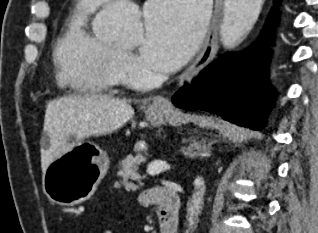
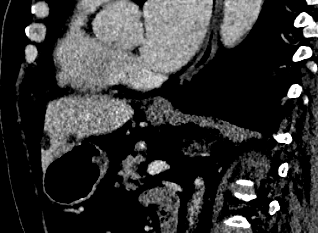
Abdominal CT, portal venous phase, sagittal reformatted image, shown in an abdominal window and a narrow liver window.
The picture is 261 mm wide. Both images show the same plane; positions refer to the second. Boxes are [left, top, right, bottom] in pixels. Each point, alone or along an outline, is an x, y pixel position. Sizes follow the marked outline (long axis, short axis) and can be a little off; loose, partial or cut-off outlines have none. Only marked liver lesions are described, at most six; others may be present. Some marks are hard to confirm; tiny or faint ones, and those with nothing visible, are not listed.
On this image: Two focal liver lesions are marked on this plane. (1) Round hypoattenuating focal lesion, 10 by 9 mm, in the left liver lobe, within [67, 134, 76, 143]. (2) Hypoattenuating lesion in the left lobe, subcapsular, at (46, 145). Lesion 1's attenuation is about 10 HU; the adjacent liver is about 105 HU.
IMPRESSION: Two liver lesions in the left lobe on this plane.